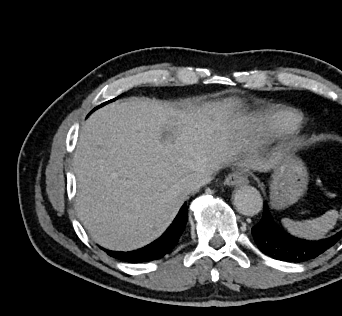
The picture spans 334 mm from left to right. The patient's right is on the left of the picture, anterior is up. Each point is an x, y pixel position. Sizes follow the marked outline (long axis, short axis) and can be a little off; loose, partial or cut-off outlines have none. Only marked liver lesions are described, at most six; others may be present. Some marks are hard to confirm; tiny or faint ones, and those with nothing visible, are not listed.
Abdominal CT, portal venous phase, axial image, abdominal window (level 60, width 360 HU).
This slice shows three marked liver lesions. (1) Hypoattenuating lesion, in the liver, at (169, 133). (2) Hypoattenuating lesion in the left lobe, at (265, 154). (3) Hypoattenuating lesion, 3 mm, in the right lobe, at (97, 146). Lesion 3 is too small to characterize. Lesion 1's attenuation is about 70 HU; the adjacent liver is about 95 HU.